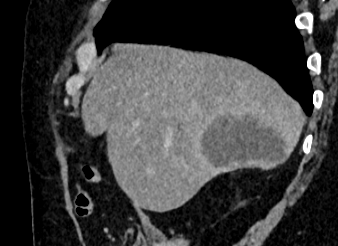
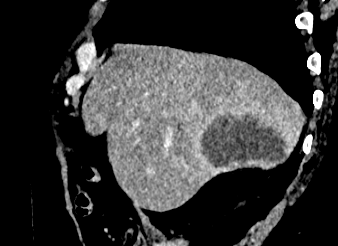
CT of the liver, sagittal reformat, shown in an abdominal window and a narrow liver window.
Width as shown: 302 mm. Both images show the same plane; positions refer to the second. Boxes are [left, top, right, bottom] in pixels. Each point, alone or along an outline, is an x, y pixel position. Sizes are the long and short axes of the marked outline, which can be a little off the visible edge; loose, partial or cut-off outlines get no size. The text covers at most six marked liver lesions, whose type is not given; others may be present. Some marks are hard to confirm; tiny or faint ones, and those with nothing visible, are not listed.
Description: This plane shows an ovoid hypoattenuating mass in the right hepatic lobe, about 76 x 48 mm. It is hypoattenuating to the liver parenchyma by about 55 HU (25 versus 80 HU). Its edge follows 226,114 238,116 249,114 257,118 260,124 273,127 279,133 280,137 285,143 283,158 270,164 269,166 263,166 262,164 252,162 247,164 233,164 232,166 215,167 202,152 202,136 216,117.
Conclusion: Ovoid hypoattenuating mass in the right hepatic lobe, up to 7.6 cm here.